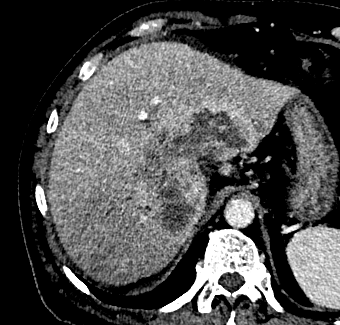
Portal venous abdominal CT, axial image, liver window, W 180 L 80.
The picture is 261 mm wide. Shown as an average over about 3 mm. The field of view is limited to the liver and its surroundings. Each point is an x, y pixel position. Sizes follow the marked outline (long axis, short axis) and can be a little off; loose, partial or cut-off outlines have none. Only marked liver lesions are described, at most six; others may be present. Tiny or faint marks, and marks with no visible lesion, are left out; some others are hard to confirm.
FINDINGS: This slice shows two marked liver lesions. (1) Large hypoattenuating mass, in the liver, at (213, 137). (2) Hypoattenuating lesion in the left liver lobe, at (259, 127). Lesion 1 is hypoattenuating to the liver parenchyma by about 35 HU (60 versus 95 HU). It enhances only in part, measuring from about 25 to 95 HU. Its outline is notched, as when neighboring lesions touch.
Conclusion: Two liver lesions in both lobes on this slice.